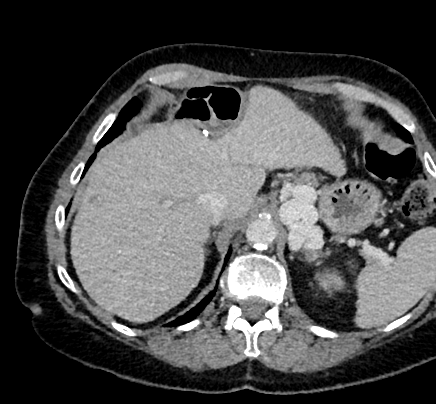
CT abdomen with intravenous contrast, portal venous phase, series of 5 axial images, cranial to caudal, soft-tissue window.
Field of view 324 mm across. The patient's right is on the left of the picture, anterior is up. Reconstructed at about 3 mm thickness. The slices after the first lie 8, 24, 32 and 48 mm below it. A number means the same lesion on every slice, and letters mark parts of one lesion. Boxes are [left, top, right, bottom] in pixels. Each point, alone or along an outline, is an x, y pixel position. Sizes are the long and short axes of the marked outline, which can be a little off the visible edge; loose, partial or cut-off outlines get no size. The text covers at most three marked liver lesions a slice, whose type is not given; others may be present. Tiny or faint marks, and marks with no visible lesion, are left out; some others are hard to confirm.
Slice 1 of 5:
(1) This slice shows a hypoattenuating lesion in the right lobe. It is larger on the slices below. It lies at (93, 198).
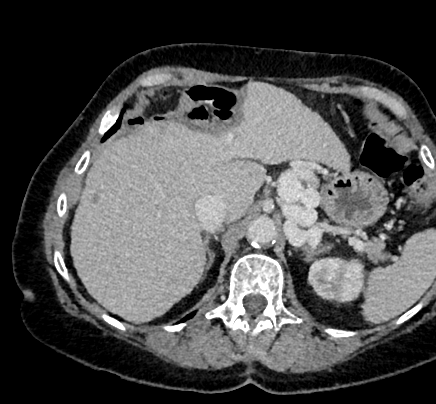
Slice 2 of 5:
(1) This slice shows a hypoattenuating focal lesion in the right liver lobe, about 6 mm. At this size it is too small to characterize. Location on the image: [92, 195, 97, 202].
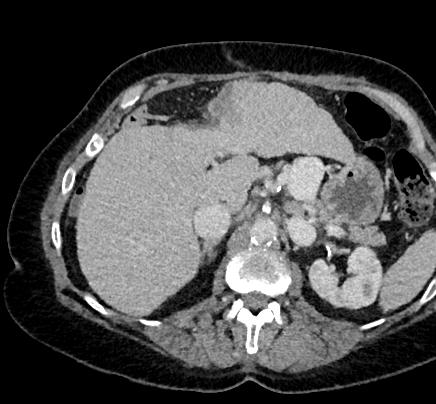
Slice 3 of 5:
(2) This slice shows a hypoattenuating lesion in the left lobe. Its attenuation is about 65 HU; the adjacent liver is about 100 HU. Position: (224, 106).
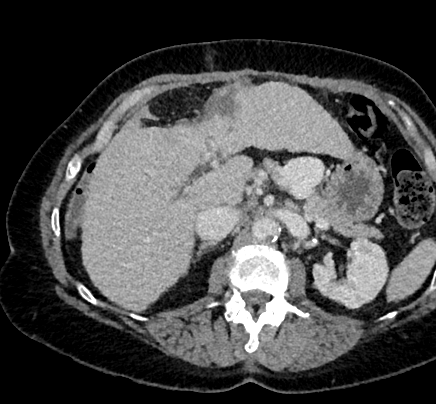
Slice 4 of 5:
(2) This slice shows a round hypoattenuating, poorly enhancing lesion in the left liver lobe, about 23 by 21 mm. It is hypoattenuating to the liver parenchyma by about 65 HU (40 versus 105 HU). Location on the image: [209, 91, 239, 119].
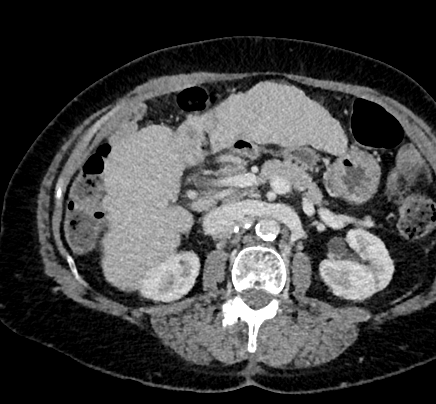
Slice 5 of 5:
(3) A hypoattenuating lesion is seen in the liver; it measures about 10 by 8 mm on this slice. It is hypoattenuating to the liver parenchyma by about 40 HU (60 versus 100 HU). Its bounding box is [187, 127, 197, 139].
IMPRESSION: These slices show three marked liver lesions in both lobes.